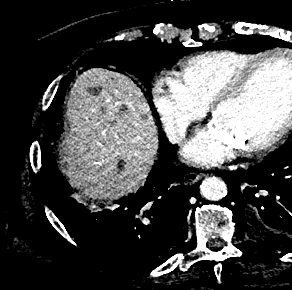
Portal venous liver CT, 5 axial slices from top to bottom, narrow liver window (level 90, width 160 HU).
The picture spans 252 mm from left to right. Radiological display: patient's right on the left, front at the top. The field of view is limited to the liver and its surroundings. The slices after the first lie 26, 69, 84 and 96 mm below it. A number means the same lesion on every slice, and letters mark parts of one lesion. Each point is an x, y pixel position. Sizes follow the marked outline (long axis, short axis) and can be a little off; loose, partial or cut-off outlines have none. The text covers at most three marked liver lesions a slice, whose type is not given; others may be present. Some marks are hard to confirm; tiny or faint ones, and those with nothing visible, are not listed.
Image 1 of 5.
This slice shows six marked liver lesions. (1) Poorly enhancing, hypoattenuating lesion, 1.3 x 0.9 cm, in the right lobe, anteriorly, at (95, 90). (2) Hypoattenuating lesion, 0.9 x 0.7 cm, in the right lobe, at (121, 164). (3) 0.8 cm hypoattenuating lesion in the right hepatic lobe, at (123, 109). Lesion 1 measures about 60 HU against about 110 HU in the liver around it.
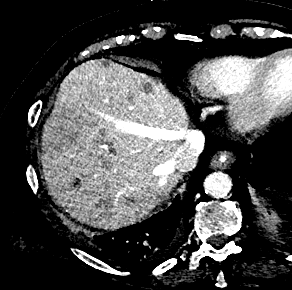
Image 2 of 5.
At least seven marked liver lesions are seen on this slice. (4) Rounded hypoattenuating lesion, 1.1 x 1.0 cm, in the liver, at (146, 87). (5) Hypoattenuating lesion in the right liver lobe, posteriorly, at (105, 204). (6) Hypoattenuating focal lesion, 0.9 x 0.7 cm, in the right lobe, at (77, 182). Lesion 6 is too small to characterize. Lesion 4's attenuation is about 80 HU; the adjacent liver is about 125 HU.
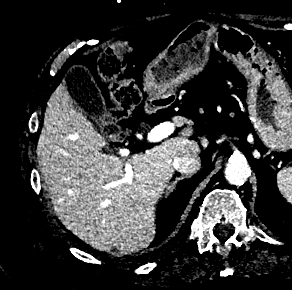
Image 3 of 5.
Two focal liver lesions are marked on this slice. (7) Hypoattenuating focal lesion, 0.8 cm, in the right liver lobe, posteriorly, at (114, 250). (8) 0.4 cm hypoattenuating focal lesion in the right hepatic lobe, at (80, 175). Both are too small to characterize.
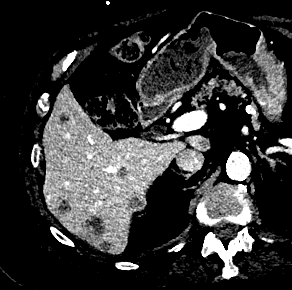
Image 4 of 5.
Six focal liver lesions are marked on this slice. (9) Poorly enhancing, hypoattenuating focal lesion in the right lobe, toward the back, at (94, 227). (10) Rounded poorly enhancing, hypoattenuating lesion, 1.1 x 1.1 cm, in the right hepatic lobe, posteriorly, at (63, 206). (11) Hypoattenuating focal lesion, 1.2 x 1.0 cm, in the right lobe, toward the back, at (136, 202). Lesion 9 is hypoattenuating to the liver parenchyma by about 50 HU (60 versus 110 HU).
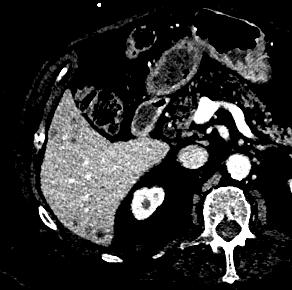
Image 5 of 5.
This slice shows five marked liver lesions. (9) Hypoattenuating focal lesion in the right liver lobe, posteriorly, at (90, 231). (12) 0.7 cm hypoattenuating lesion in the right liver lobe, at (53, 133). (13) Hypoattenuating lesion in the right liver lobe, at (73, 121). It is larger on the slices above. Lesion 12 is too small to characterize. Lesion 9's attenuation is about 70 HU; the adjacent liver is about 100 HU.
IMPRESSION: The scan holds more than 15 marked liver lesions.